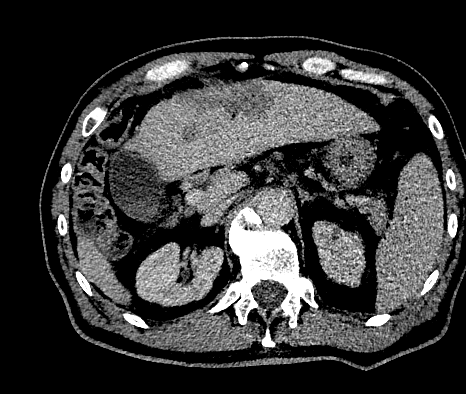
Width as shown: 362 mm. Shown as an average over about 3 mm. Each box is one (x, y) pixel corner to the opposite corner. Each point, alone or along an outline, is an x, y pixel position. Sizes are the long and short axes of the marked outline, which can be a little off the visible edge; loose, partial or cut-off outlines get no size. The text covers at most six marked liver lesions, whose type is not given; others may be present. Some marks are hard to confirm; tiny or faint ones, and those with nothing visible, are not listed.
CT of the liver, axial slice, liver window.
FINDINGS: This slice shows two marked areas that join into one lesion outside it. (1a) Large hypoattenuating part, mainly in the left lobe, subcapsular, at (250, 97). It is larger on the slices above. (1b) Oval hypoattenuating part, in the liver, at (189, 133). It is larger on the slices above. Part 1a's attenuation is about 50 HU; the adjacent liver is about 70 HU.